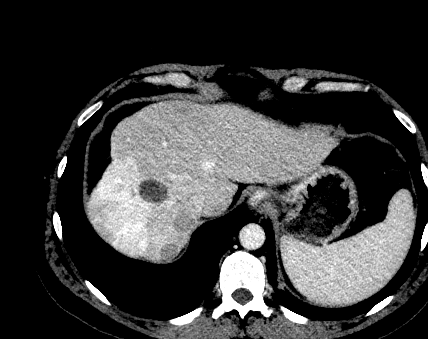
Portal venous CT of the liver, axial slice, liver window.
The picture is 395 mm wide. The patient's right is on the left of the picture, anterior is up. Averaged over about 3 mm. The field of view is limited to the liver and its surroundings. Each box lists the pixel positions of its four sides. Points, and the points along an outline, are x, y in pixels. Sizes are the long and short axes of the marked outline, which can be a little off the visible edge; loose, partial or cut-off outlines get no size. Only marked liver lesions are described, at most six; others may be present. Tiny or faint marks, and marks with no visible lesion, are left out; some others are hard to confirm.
On this image: This slice shows three marked liver lesions. (1) 27 by 21 mm oval hypoattenuating focal lesion in the right hepatic lobe, outline (146, 180) (154, 180) (164, 185) (167, 191) (166, 198) (160, 202) (152, 202) (144, 199) (140, 195) (139, 188) (141, 183). (2) Hypoattenuating focal lesion, 20 by 16 mm, in the right hepatic lobe, posteriorly, outline (179, 215) (188, 215) (193, 219) (193, 224) (188, 230) (178, 231) (175, 229) (173, 225) (173, 221). (3) Hypoattenuating lesion, 16 by 15 mm, in the right liver lobe, posteriorly, outline (166, 242) (172, 242) (177, 247) (176, 253) (171, 257) (165, 256) (161, 251) (162, 246). Lesion 1 measures about 40 HU against about 125 HU in the liver around it. It is well defined.
IMPRESSION: Three liver lesions in the right lobe, the largest 2.7 cm on this slice. All are hypoattenuating to the liver.